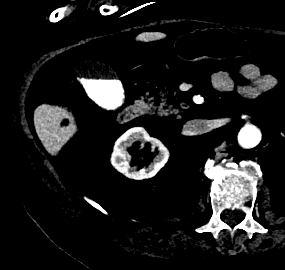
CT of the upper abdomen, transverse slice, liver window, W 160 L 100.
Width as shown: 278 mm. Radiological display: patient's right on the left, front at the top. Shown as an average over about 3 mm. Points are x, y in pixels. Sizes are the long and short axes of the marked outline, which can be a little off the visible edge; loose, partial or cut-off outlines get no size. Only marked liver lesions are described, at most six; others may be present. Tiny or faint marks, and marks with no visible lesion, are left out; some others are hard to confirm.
Description: There is a hypoattenuating lesion in the right lobe, measuring about 1.0 x 0.8 cm. Its margin is well defined. Position: (65, 122).
Impression: Hypoattenuating lesion in the right lobe, 1.0 cm on this slice.